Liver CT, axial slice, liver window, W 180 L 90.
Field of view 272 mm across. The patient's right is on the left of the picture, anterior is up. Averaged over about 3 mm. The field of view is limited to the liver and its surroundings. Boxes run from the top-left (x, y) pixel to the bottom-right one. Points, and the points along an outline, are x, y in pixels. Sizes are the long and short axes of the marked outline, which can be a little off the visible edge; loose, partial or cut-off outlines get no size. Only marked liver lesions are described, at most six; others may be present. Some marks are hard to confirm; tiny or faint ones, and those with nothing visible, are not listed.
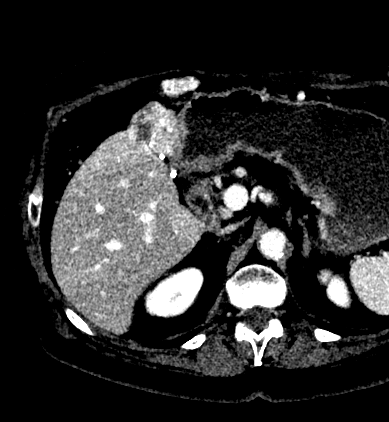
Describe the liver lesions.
This slice shows a lobulated heterogeneous mass lesion in the liver.
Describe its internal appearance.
Its attenuation is heterogeneous, from about 50 to 160 HU. It could be a cluster of lesions or two adjacent lesions that have merged.
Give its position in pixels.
Location on the image: (144, 124).